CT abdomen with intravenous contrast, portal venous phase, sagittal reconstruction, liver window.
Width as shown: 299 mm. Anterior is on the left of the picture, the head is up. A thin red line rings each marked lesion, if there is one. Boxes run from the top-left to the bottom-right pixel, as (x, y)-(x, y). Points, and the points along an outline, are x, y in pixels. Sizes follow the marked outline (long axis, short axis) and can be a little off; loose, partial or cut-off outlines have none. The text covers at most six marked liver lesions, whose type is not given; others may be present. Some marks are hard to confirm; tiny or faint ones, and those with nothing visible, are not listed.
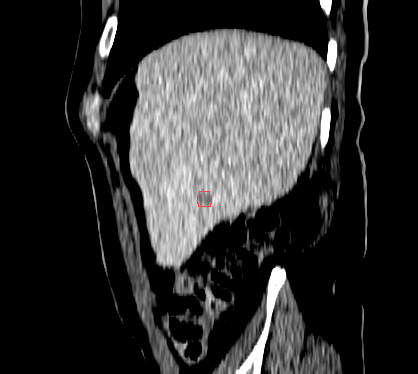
On this image: This plane shows a hypoattenuating lesion in the right liver lobe, about 11 by 10 mm. It is hypoattenuating to the liver parenchyma by about 25 HU (85 versus 110 HU).
Impression: Hypoattenuating lesion in the right liver lobe, up to 1.1 cm here.